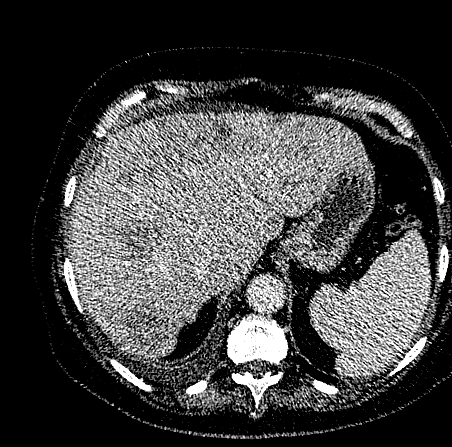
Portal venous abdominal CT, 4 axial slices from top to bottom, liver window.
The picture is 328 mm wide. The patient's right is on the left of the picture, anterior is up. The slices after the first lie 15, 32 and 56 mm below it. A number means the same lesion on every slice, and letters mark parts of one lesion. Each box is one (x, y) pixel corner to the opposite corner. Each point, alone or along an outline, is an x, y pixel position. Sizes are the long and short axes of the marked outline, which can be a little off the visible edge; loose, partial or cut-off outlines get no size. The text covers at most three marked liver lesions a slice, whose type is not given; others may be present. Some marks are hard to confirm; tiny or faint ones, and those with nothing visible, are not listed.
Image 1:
At least four marked liver lesions are seen on this slice. (1) Hypoattenuating lesion, 31 by 26 mm, in the right hepatic lobe, within (120, 222) to (161, 258). (2) Hypoattenuating lesion, in the right lobe, posteriorly, at (146, 317). (3) Poorly enhancing, hypoattenuating focal lesion in the left lobe, at (221, 131). It is larger on the slices above. Lesion 1 measures about 70 HU against about 90 HU in the liver around it.
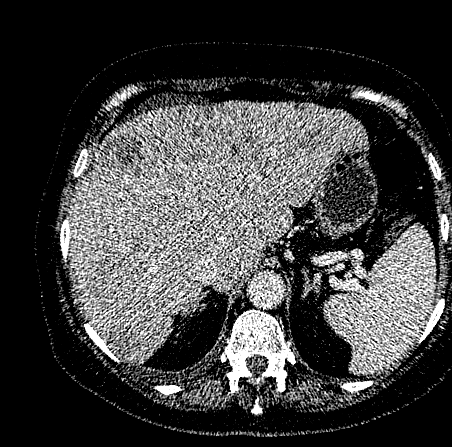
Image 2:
(4) There is a hypoattenuating lesion mostly in the right hepatic lobe. This slice passes near its upper end. It measures about 65 HU against about 85 HU in the liver around it. Position: (123, 155).
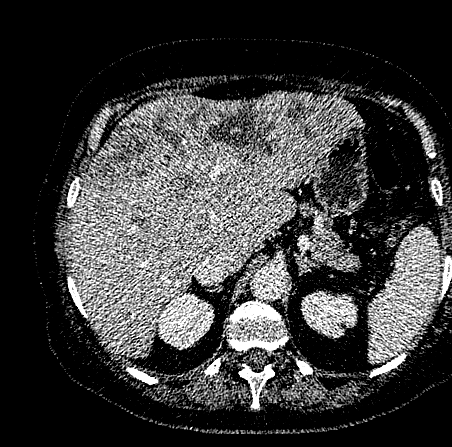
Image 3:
There are four marked areas on this slice; they are parts of three liver lesions. (4) Large hypoattenuating lesion in the liver, subcapsular, at (246, 127). (5) Hypoattenuating lesion, in the liver, at (183, 183). (6a) 17 by 14 mm hypoattenuating, poorly enhancing part in the left lobe, within (287, 100) to (305, 122). Lesion 4 measures about 60 HU against about 85 HU in the liver around it. It may consist of adjoining lesions.
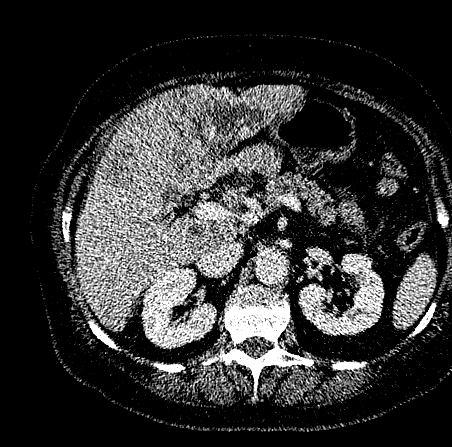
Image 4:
This slice shows at least four marked areas, which belong to at least three liver lesions. (4a) Large hypoattenuating part, mostly in the left hepatic lobe, subcapsular, at (218, 125). (4b) Hypoattenuating part in the right hepatic lobe, at (115, 169). (7) Hypoattenuating, poorly enhancing lesion in the liver, at (171, 195). This slice passes near its upper end. Part 4a is hypoattenuating to the liver parenchyma by about 30 HU (50 versus 80 HU).
IMPRESSION: The scan holds more than 15 marked liver lesions in both lobes.